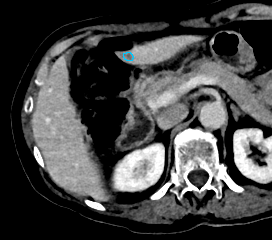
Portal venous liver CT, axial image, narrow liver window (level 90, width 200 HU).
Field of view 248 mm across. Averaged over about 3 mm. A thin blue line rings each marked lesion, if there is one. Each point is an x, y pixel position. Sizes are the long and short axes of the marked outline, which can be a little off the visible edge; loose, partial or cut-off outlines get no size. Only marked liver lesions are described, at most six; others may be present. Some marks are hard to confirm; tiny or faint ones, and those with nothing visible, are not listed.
On this image: This slice shows a hypoattenuating lesion in the liver, about 8 x 6 mm. It is too small to characterize.
IMPRESSION: Hypoattenuating lesion, 8 mm, in the liver.